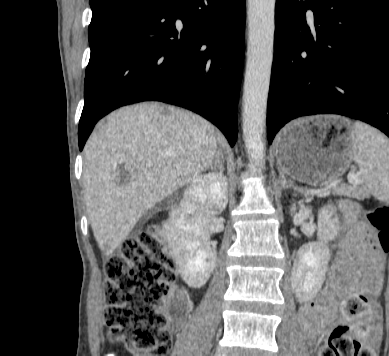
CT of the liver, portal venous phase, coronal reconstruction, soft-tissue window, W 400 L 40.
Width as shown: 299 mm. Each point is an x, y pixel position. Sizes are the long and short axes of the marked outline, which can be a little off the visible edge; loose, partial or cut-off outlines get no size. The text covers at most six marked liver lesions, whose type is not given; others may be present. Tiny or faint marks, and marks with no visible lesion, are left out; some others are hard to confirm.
Description: Two focal liver lesions are marked on this plane. (1) Oval poorly enhancing, hypoattenuating focal lesion, 17 by 13 mm, in the right hepatic lobe, at (123, 177). (2) 7 mm hypoattenuating lesion in the right lobe, abutting the liver capsule, at (166, 111). Lesion 1 measures about 40 HU against about 105 HU in the liver around it.
Summary: Multiple liver lesions in the right lobe, up to 1.7 cm here.